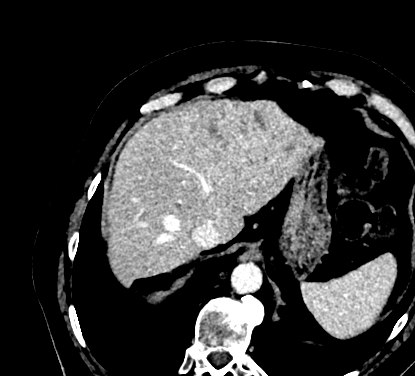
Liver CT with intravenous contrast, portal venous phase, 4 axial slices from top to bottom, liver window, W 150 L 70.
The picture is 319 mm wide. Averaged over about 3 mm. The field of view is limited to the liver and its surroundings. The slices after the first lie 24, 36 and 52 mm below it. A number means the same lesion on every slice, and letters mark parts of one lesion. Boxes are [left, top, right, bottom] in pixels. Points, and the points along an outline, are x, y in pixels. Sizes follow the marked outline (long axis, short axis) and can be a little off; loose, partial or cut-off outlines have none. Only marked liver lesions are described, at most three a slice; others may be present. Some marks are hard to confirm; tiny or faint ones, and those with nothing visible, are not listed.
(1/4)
One marked liver lesion appears as two separate parts on this slice. (1a) Oval hypoattenuating part in the left lobe, at (257, 114). This slice passes near its upper end. (1b) Ovoid hypoattenuating part in the left hepatic lobe, at (212, 128). This slice passes near its upper end. Part 1a is hypoattenuating to the liver parenchyma by about 35 HU (65 versus 100 HU).
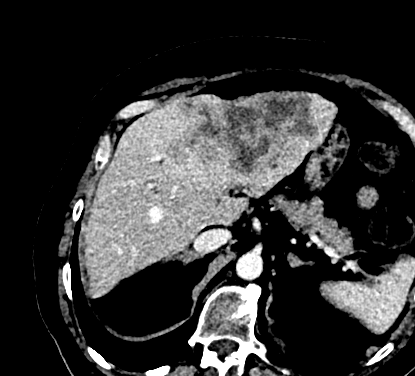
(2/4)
(1) Large lobulated hypoattenuating lesion in the left hepatic lobe, subcapsular. It is hypoattenuating to the liver parenchyma by about 35 HU (65 versus 100 HU). It enhances only in part, measuring from about 35 to 95 HU. It lies at (268, 129).
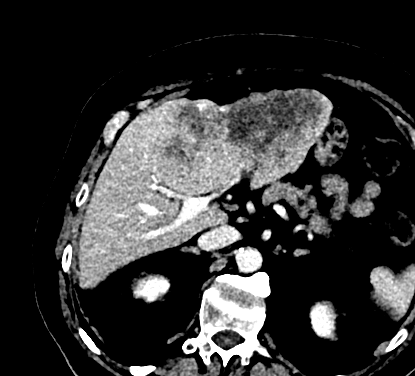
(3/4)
(1) There is a large hypoattenuating lesion in the left lobe, abutting the liver capsule. It measures about 55 HU against about 95 HU in the liver around it. It enhances only in part, measuring from about 25 to 90 HU. Position: (269, 129).
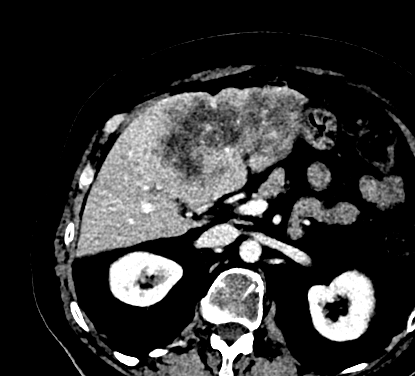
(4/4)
(1) Lobulated hypoattenuating lesion mostly in the left hepatic lobe, about 116 x 71 mm overall. It is hypoattenuating to the liver parenchyma by about 40 HU (55 versus 95 HU). It enhances only in part, measuring from about 25 to 90 HU. Position: [155, 90, 298, 186].
Impression: Marked liver lesions in the left lobe; areas that are separate on one slice join above or below it.